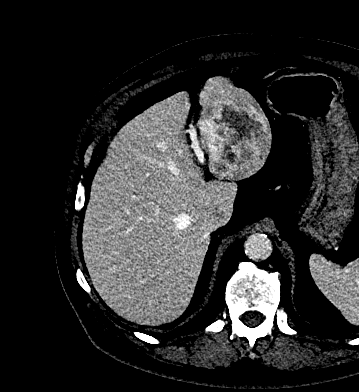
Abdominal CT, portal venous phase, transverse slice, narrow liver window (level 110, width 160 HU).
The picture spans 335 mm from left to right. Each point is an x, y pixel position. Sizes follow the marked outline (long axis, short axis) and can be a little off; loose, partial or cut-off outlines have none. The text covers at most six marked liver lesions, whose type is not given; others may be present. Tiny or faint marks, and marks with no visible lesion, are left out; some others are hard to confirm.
This slice shows two marked areas that join into one lesion outside it. (1a) Large hypoattenuating part, in the left liver lobe, at (243, 141). (1b) Hypoattenuating part in the left hepatic lobe, at (208, 113). Part 1a measures about 90 HU against about 120 HU in the liver around it. It shows heterogeneous contrast enhancement, from about 55 to 130 HU. It may consist of adjoining lesions.